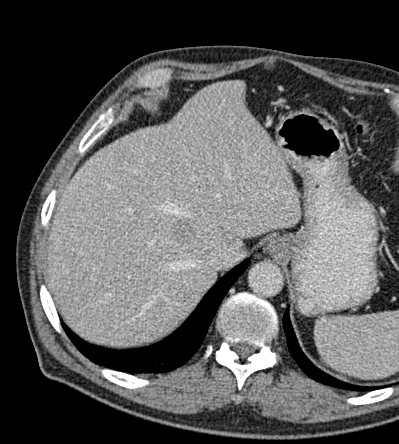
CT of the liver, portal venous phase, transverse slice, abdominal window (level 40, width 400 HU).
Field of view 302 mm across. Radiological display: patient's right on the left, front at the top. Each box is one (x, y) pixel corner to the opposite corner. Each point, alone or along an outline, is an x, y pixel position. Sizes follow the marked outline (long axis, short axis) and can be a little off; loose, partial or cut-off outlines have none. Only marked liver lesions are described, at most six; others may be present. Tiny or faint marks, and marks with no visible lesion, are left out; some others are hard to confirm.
- Findings: There is a rounded hypoattenuating focal lesion in the liver, measuring about 20 by 19 mm.
- Appearance: It measures about 75 HU against about 100 HU in the liver around it.
- Position: It lies within (171, 218) to (195, 243).
- Impression: Rounded hypoattenuating focal lesion in the liver, 2.0 cm on this slice.